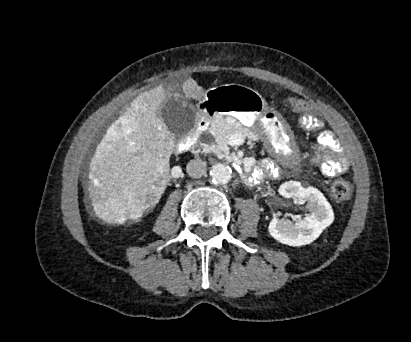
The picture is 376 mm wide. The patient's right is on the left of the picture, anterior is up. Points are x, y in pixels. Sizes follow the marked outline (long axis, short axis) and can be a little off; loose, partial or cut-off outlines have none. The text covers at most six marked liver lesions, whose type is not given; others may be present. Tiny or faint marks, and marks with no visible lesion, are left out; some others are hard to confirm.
Portal venous abdominal CT, axial slice, soft-tissue window.
Round hypoattenuating lesion in the right hepatic lobe. This slice passes near its lower end. Its attenuation is about 75 HU; the adjacent liver is about 110 HU. Position: (149, 198).